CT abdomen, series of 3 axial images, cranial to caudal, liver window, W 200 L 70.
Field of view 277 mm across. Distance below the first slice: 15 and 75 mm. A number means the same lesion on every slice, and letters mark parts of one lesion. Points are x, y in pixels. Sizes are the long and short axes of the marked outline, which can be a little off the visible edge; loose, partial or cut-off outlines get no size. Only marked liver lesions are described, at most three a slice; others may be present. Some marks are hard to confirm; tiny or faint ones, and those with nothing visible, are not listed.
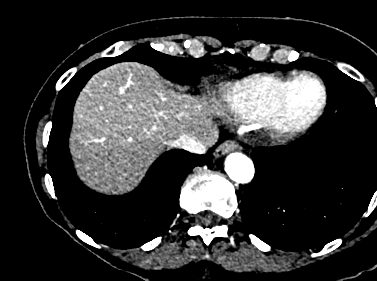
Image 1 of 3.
No liver lesion is outlined on this slice.
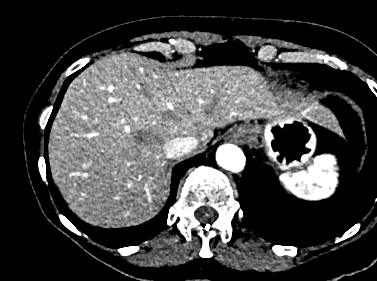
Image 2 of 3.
No liver lesion is outlined on this slice.
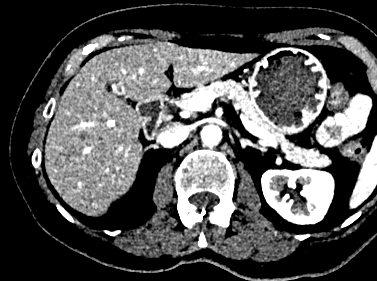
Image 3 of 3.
No liver lesion is outlined on this slice.
Summary: No liver lesion was marked on any slice.